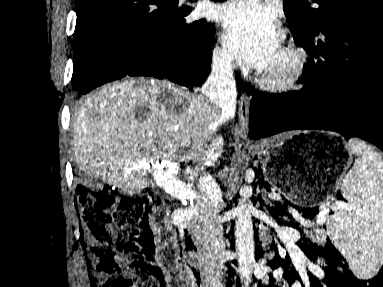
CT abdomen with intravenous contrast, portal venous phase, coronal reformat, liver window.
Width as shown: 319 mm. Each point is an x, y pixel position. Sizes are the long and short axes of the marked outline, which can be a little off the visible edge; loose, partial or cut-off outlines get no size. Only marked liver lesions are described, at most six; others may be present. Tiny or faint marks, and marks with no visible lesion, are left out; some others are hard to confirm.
At least three marked liver lesions are seen on this plane. (1) Oval hypoattenuating lesion, 2.6 x 1.7 cm, mostly in the right hepatic lobe, at (176, 106). (2) Hypoattenuating, poorly enhancing focal lesion, in the right hepatic lobe, at (142, 111). This plane passes near its edge. (3) Hypoattenuating lesion, 1.2 x 0.9 cm, in the liver, at (183, 151). Lesion 1 is hypoattenuating to the liver parenchyma by about 30 HU (60 versus 90 HU).